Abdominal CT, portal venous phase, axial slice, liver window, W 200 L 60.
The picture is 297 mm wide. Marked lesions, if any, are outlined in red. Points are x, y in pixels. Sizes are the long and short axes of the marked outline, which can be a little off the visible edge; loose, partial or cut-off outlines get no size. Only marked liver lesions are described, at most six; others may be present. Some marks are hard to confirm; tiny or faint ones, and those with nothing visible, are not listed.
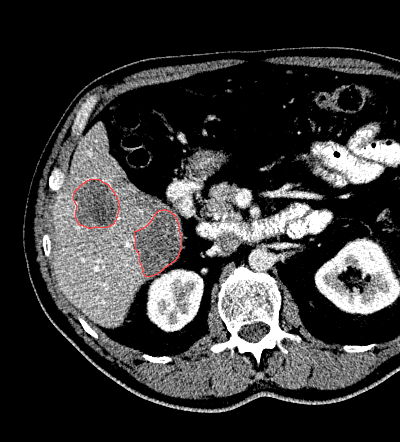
Findings: Two marked liver lesions are seen on this slice. (1) Poorly enhancing, hypoattenuating lesion, 5.0 x 3.6 cm, in the right hepatic lobe, abutting the liver capsule, at (158, 244). (2) Rounded hypoattenuating, poorly enhancing mass lesion, 3.7 x 3.3 cm, in the right hepatic lobe, at (97, 205). Lesion 1 measures about 45 HU against about 80 HU in the liver around it.
IMPRESSION: Multiple liver lesions in the right lobe, up to 5.0 cm here.